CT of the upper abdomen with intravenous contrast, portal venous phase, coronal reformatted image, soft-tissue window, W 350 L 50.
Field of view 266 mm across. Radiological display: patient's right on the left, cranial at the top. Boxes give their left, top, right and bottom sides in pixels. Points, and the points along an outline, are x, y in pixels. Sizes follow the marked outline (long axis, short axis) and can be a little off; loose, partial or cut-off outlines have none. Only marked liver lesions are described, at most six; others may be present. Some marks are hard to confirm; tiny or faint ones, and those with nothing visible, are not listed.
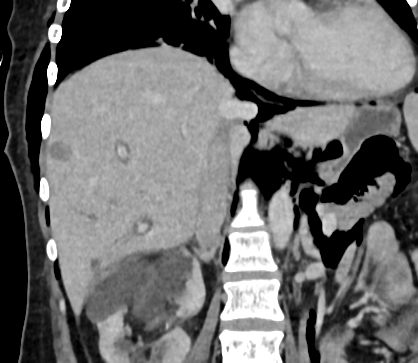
{"findings": "Two marked liver lesions are seen on this plane. (1) Round hypoattenuating, poorly enhancing lesion, 1.5 x 1.4 cm, in the right lobe, within left=50, top=141, right=71, bottom=161. (2) Hypoattenuating lesion in the right liver lobe, at (95, 264).", "appearance": "Lesion 1 measures about 55 HU against about 100 HU in the liver around it.", "impression": "Multiple liver lesions in the right lobe."}